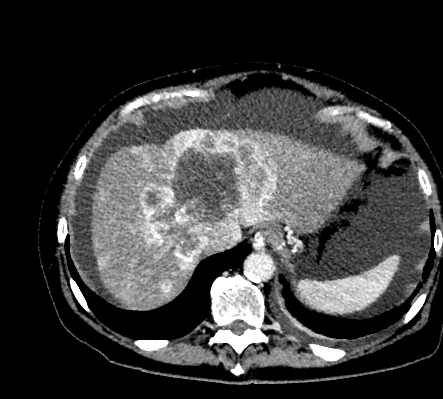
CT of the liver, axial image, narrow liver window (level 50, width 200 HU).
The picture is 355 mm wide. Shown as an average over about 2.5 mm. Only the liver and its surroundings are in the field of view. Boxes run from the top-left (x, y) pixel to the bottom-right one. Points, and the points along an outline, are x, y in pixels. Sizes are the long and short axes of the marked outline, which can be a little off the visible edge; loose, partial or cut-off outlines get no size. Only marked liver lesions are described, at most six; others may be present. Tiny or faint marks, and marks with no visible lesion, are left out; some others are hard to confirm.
- Findings: At least two marked liver lesions are seen on this slice. (1) Large lobulated heterogeneous mass lesion in the liver, at (214, 179). (2) Hyperattenuating lesion, 7 mm, in the right lobe, toward the back, outline 165,283 169,285 169,288 167,290 164,290 162,287 162,285.
- Appearance: Lesion 1's attenuation is heterogeneous, from about 15 to 115 HU. Its outline is notched, as when neighboring lesions touch.
- Impression: Multiple liver lesions in both lobes.